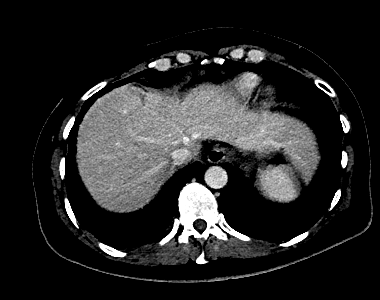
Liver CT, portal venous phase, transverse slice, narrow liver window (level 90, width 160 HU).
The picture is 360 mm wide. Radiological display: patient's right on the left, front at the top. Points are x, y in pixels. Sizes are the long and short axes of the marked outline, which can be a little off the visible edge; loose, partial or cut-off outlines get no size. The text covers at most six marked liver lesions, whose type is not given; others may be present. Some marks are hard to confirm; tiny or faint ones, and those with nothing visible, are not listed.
{"findings": "There is a hypoattenuating lesion in the liver.", "appearance": "It measures about 75 HU against about 105 HU in the liver around it.", "position": "(141, 96).", "impression": "Hypoattenuating lesion in the liver on this slice."}